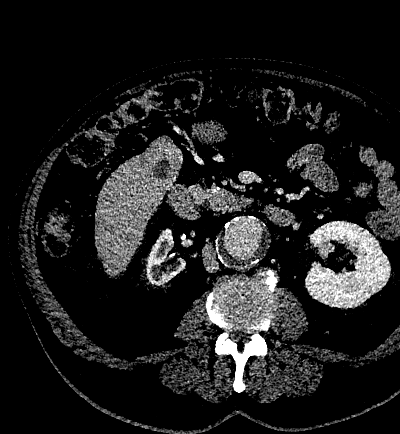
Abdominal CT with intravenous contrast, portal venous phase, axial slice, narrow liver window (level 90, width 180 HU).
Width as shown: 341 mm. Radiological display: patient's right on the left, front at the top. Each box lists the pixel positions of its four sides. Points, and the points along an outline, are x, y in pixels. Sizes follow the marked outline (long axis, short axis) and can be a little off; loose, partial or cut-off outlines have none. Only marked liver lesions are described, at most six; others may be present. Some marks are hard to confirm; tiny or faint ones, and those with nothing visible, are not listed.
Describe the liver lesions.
A poorly enhancing, hypoattenuating lesion is seen in the liver.
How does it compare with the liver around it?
It measures about 45 HU against about 90 HU in the liver around it.
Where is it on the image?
Location on the image: (164, 169).